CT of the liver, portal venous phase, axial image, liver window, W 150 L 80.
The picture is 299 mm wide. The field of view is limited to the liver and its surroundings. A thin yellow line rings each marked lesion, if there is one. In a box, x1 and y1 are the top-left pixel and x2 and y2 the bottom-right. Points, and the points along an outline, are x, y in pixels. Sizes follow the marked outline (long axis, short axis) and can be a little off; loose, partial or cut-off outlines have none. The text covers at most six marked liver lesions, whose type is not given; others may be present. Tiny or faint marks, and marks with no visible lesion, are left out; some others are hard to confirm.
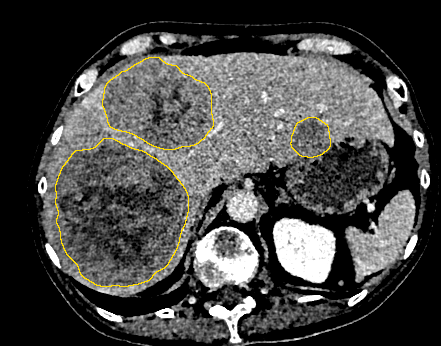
There are three marked areas on this slice; they are parts of two liver lesions. (1a) Poorly enhancing, hypoattenuating part, 101 by 90 mm, mainly in the right lobe, at (121, 212). (1b) 77 by 55 mm ovoid hypoattenuating part in the liver, at (155, 101). (2) Rounded hypoattenuating focal lesion, 27 by 26 mm, in the left liver lobe, at (311, 137). Part 1a's attenuation is about 50 HU; the adjacent liver is about 85 HU.